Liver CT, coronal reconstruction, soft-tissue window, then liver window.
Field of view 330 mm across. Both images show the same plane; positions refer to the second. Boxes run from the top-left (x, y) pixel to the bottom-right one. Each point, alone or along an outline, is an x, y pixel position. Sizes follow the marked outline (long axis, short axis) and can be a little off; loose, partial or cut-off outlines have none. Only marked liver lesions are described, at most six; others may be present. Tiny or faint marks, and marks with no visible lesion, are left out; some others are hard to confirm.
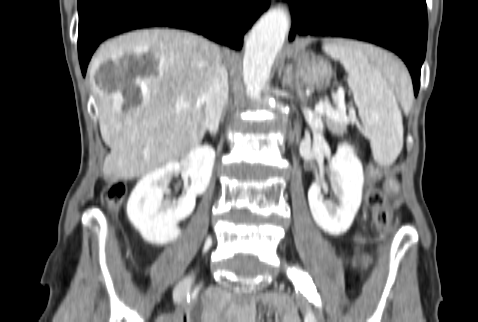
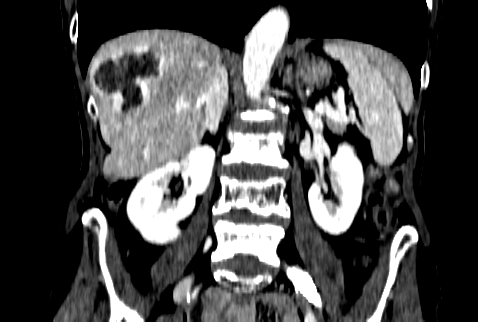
{"findings": "A lobulated hypoattenuating lesion is seen in the right liver lobe.", "appearance": "It measures about 50 HU against about 150 HU in the liver around it. Its attenuation is heterogeneous, from about 25 to 85 HU. Its outline is notched, as when neighboring lesions touch. It is well circumscribed.", "position": "(122, 76).", "impression": "Lobulated hypoattenuating lesion in the right liver lobe on this plane."}